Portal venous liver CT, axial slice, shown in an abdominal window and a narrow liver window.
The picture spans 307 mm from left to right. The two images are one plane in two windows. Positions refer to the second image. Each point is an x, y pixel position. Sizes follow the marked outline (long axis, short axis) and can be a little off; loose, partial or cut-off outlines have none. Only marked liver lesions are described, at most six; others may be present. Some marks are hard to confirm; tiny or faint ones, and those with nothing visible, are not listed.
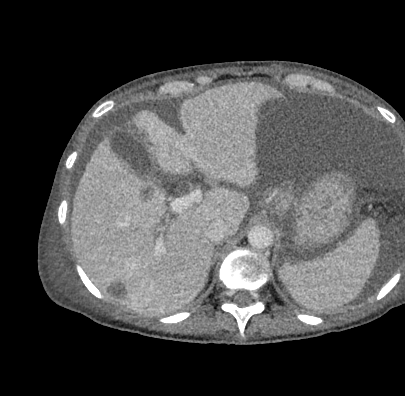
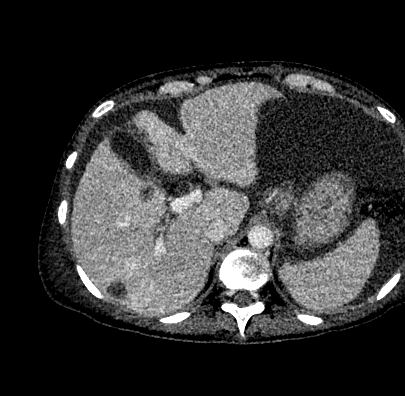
Description: This slice shows two marked liver lesions. (1) Rounded hypoattenuating lesion, 16 by 14 mm, in the right liver lobe, toward the back, at (117, 289). (2) Round poorly enhancing, hypoattenuating lesion, 12 by 10 mm, in the right lobe, at (146, 193). Lesion 1 measures about 40 HU against about 110 HU in the liver around it. It is well defined.
Summary: Multiple liver lesions in the right lobe, up to 1.6 cm here.